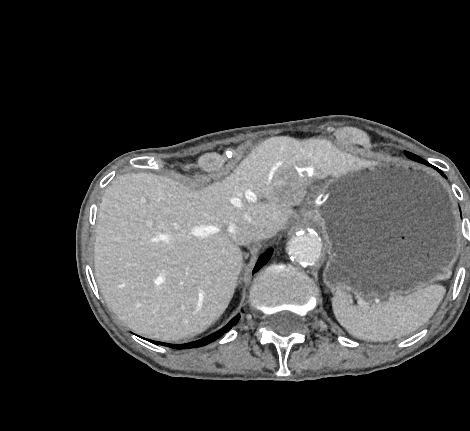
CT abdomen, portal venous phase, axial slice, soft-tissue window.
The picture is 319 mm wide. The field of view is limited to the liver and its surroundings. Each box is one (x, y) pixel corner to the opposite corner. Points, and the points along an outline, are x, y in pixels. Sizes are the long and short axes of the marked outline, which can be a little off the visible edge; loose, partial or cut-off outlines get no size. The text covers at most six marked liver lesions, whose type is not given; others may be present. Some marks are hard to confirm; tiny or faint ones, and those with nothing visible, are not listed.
Description: Hypoattenuating lesion in the liver. It is hypoattenuating to the liver parenchyma by about 30 HU (85 versus 115 HU). It shows heterogeneous contrast enhancement, from about 65 to 140 HU. Location on the image: (290, 182).
IMPRESSION: Hypoattenuating lesion in the liver.